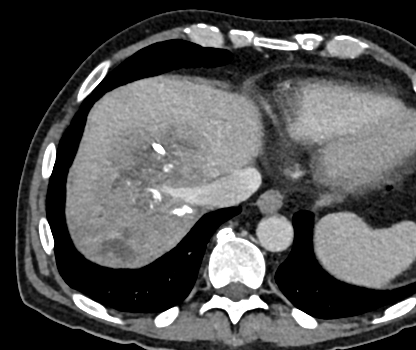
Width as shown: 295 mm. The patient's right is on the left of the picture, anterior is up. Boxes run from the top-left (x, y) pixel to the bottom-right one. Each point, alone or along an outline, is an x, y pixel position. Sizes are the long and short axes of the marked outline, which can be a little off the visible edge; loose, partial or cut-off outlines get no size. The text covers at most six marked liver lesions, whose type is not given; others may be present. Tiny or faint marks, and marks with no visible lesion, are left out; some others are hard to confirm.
CT abdomen, portal venous phase, transverse slice, abdominal window (level 60, width 360 HU).
There is a large lobulated hypoattenuating mass mainly in the right lobe. Its attenuation is about 70 HU; the adjacent liver is about 100 HU. It is heterogeneous, ranging from about 30 to 100 HU. It could be a cluster of lesions or two adjacent lesions that have merged. It contains markedly hyperattenuating material (over 1000 HU) at (161, 150). Location on the image: (133, 206).